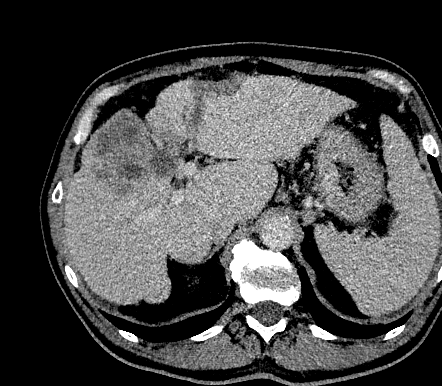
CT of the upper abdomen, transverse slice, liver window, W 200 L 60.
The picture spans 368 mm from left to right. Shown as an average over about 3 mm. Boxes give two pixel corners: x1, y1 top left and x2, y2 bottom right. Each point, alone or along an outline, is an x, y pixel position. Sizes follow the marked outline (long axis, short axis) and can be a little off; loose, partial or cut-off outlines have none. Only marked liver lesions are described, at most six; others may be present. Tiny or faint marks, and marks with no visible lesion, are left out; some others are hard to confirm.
Findings: One marked liver lesion appears as two separate parts on this slice. (1a) Large hypoattenuating part mostly in the right hepatic lobe, at (126, 155). (1b) Hypoattenuating part mostly in the left hepatic lobe, subcapsular, at (203, 91). Part 1a measures about 45 HU against about 80 HU in the liver around it.